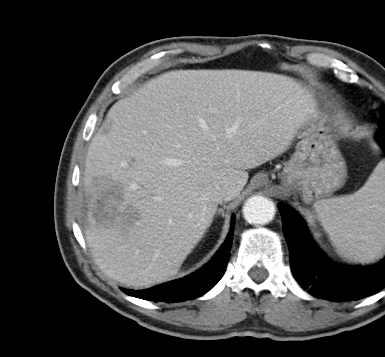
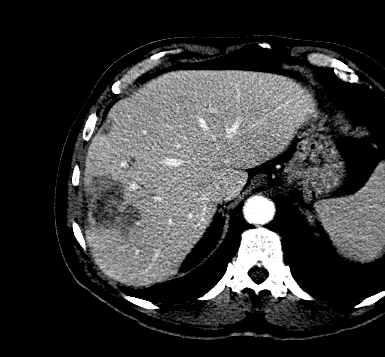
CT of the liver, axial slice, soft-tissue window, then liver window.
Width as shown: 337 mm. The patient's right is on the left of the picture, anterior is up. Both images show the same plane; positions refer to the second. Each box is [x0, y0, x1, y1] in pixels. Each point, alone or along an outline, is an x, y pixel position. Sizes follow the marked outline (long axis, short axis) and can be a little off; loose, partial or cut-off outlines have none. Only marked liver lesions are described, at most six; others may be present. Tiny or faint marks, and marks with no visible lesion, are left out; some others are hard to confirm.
{"findings": "At least two marked liver lesions are seen on this slice. (1) 56 by 39 mm hypoattenuating mass in the right hepatic lobe, within [85, 176, 140, 232]. (2) 13 by 8 mm ovoid hypoattenuating lesion in the right lobe, toward the front, within [101, 122, 112, 134].", "appearance": "Lesion 1's attenuation is about 70 HU; the adjacent liver is about 110 HU.", "impression": "Multiple liver lesions in the right lobe, up to 5.6 cm here."}